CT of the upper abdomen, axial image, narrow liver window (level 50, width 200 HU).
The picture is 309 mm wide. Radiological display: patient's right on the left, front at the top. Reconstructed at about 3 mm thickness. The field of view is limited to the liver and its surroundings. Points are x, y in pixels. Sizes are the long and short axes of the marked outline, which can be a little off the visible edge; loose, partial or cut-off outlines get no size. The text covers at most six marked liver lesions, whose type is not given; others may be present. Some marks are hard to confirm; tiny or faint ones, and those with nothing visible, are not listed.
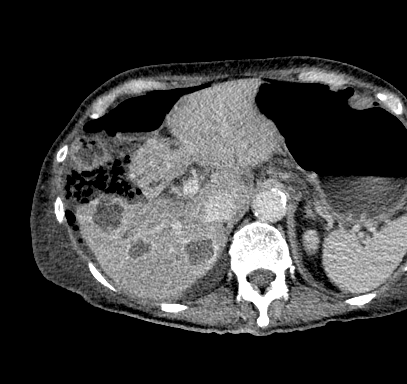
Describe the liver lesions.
Four focal liver lesions are marked on this slice. (1) Rounded hypoattenuating focal lesion, 24 by 22 mm, in the right lobe, at (108, 214). (2) Round hypoattenuating lesion, 22 by 20 mm, mostly in the right hepatic lobe, at (199, 251). (3) Ovoid hypoattenuating lesion, 16 by 12 mm, in the right lobe, at (138, 248). (4) Hypoattenuating lesion in the liver, at (245, 179). It is larger on the slices above.
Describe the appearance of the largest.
Lesion 1 is hypoattenuating to the liver parenchyma by about 45 HU (25 versus 70 HU).